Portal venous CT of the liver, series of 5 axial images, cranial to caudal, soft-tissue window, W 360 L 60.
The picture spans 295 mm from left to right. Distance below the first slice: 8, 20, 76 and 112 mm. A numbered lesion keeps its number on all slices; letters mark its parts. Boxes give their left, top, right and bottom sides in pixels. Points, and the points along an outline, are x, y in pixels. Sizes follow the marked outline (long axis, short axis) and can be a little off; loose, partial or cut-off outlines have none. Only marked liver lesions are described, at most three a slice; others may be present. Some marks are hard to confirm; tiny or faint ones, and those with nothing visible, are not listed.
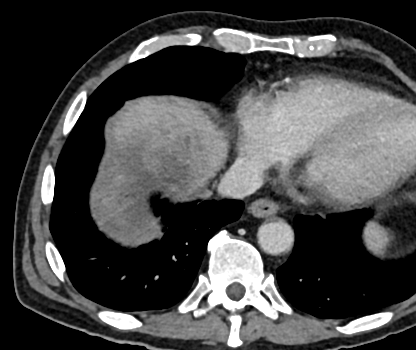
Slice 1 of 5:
(1) Large hypoattenuating mass lesion in the liver. It is hypoattenuating to the liver parenchyma by about 45 HU (45 versus 90 HU). It is partially enhancing, ranging from about 15 to 80 HU. It lies at (161, 158).
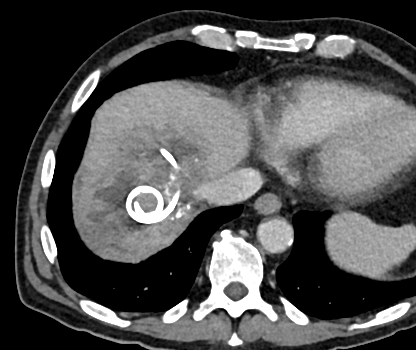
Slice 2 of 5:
(1) There is a large lobulated hypoattenuating mass mostly in the right hepatic lobe. It is hypoattenuating to the liver parenchyma by about 40 HU (60 versus 100 HU). It is heterogeneous, ranging from about 15 to 125 HU. Location on the image: (152, 158).
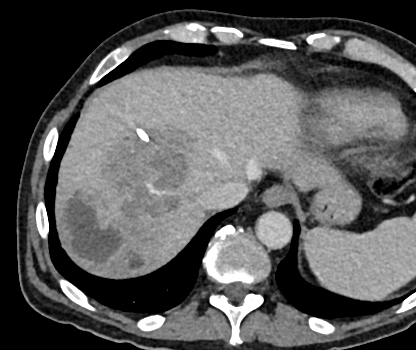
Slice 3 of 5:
(1) This slice shows a lobulated hypoattenuating mass mostly in the right hepatic lobe, about 11.8 x 7.2 cm overall. It is hypoattenuating to the liver parenchyma by about 35 HU (65 versus 100 HU). It enhances only in part, measuring from about 20 to 95 HU. Position: left=60, top=128, right=192, bottom=275.
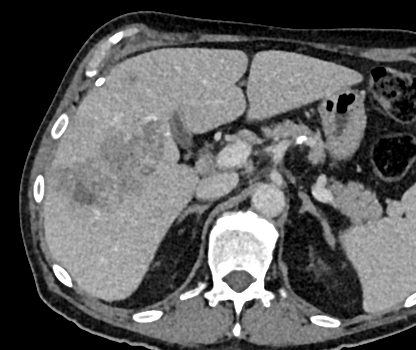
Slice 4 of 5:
Two focal liver lesions are marked on this slice. (2) Hypoattenuating mass lesion, 9.2 x 4.9 cm, mainly in the right lobe, within left=51, top=120, right=167, bottom=210. (3) Hypoattenuating lesion in the liver, at (131, 78). This slice passes near its lower end. Lesion 2 measures about 75 HU against about 105 HU in the liver around it. It enhances unevenly, from about 40 to 105 HU.
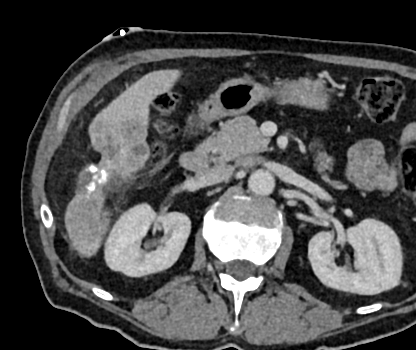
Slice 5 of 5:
(2) A large lesion is seen in the right liver lobe. It enhances unevenly, from about 45 to 110 HU. It could be a cluster of lesions or two adjacent lesions that have merged. It lies at (123, 150).
Summary: Three marked liver lesions are seen on these slices.